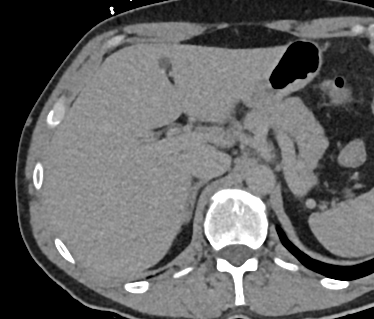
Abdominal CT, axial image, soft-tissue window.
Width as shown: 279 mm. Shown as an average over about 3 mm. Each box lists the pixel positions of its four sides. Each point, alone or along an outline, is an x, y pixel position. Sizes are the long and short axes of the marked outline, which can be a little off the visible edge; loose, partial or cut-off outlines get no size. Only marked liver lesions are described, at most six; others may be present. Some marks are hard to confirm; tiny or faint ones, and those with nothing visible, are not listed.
A round hypoattenuating lesion is seen in the liver; it measures about 10 x 9 mm on this slice. It measures about 15 HU against about 75 HU in the liver around it. It is well circumscribed. Its outline runs through (162, 57) (166, 57) (169, 60) (169, 67) (162, 68) (159, 66) (159, 59).